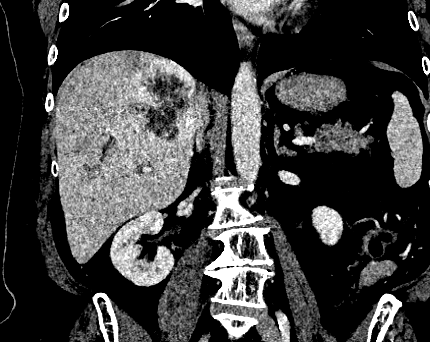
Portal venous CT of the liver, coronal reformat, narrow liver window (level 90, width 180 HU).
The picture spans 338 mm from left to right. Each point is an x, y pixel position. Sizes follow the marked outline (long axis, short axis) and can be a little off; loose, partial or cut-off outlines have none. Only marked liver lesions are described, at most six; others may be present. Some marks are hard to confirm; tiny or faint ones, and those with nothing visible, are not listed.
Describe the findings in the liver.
A large lobulated heterogeneously enhancing mass is seen mainly in the right lobe.
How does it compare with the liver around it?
It is partially enhancing, ranging from about 20 to 145 HU. It may consist of adjoining lesions.
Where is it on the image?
It lies at (159, 101).